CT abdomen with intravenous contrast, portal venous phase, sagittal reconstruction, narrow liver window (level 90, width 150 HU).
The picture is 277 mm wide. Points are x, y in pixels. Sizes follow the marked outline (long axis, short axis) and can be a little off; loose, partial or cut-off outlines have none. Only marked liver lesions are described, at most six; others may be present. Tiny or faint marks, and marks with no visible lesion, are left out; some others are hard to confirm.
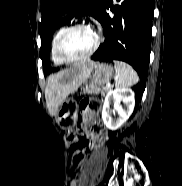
An oval hypoattenuating mass lesion is seen mainly in the left lobe; it measures about 41 x 22 mm on this plane. It measures about 90 HU against about 115 HU in the liver around it.